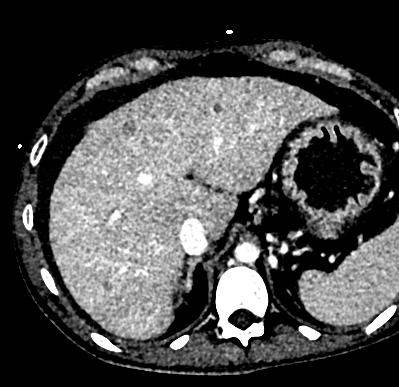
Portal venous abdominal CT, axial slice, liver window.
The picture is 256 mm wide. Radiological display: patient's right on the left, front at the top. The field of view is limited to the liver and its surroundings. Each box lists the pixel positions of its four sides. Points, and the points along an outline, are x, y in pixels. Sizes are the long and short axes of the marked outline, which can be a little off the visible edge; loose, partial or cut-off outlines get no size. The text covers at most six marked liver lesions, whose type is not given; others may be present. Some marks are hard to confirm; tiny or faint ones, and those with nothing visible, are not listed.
Two focal liver lesions are marked on this slice. (1) 0.8 cm hypoattenuating focal lesion in the liver, within left=123, top=122, right=134, bottom=133. (2) 0.6 cm hypoattenuating focal lesion in the left liver lobe, within left=213, top=104, right=220, bottom=112. At this size, both are too small to characterize.